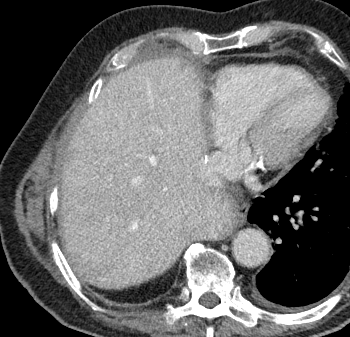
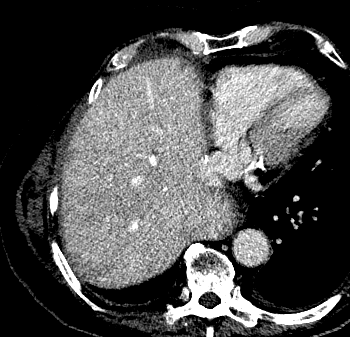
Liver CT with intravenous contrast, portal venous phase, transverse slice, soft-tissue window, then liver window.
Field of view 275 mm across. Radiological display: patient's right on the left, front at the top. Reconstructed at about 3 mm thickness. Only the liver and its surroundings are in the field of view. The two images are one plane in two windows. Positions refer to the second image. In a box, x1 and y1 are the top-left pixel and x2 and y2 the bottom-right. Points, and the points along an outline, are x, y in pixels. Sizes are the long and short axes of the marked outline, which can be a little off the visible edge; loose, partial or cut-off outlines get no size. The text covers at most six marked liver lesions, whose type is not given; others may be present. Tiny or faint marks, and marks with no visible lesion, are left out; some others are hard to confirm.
There is a hypoattenuating focal lesion in the liver. Location on the image: (182, 65).